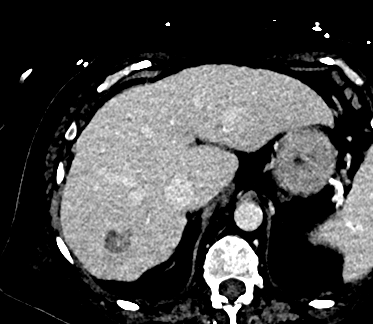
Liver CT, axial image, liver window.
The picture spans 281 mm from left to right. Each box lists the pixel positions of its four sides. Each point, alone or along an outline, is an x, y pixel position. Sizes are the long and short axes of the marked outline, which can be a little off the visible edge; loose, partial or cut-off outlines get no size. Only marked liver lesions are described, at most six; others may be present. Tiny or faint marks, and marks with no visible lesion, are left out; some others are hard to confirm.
FINDINGS: A round hypoattenuating focal lesion is seen in the right lobe, posteriorly; it measures about 22 by 19 mm on this slice. It is hypoattenuating to the liver parenchyma by about 35 HU (60 versus 95 HU). Its outline runs through (111, 230) (128, 230) (130, 232) (130, 244) (125, 250) (120, 252) (112, 252) (105, 247) (105, 236) (107, 232).
Conclusion: Round hypoattenuating focal lesion, 2.2 cm, in the right lobe.